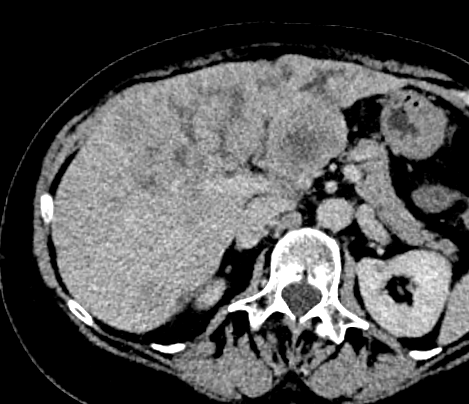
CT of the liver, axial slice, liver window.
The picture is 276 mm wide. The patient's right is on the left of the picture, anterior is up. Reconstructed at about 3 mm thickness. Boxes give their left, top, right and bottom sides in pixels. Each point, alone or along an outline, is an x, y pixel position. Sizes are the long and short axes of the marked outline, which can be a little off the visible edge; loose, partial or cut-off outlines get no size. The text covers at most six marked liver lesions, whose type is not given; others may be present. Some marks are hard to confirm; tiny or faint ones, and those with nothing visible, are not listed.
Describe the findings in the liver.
There are at least four marked areas on this slice; they are parts of at least three liver lesions. (1a) Large slightly hypoattenuating part, in the liver, at (212, 123). (2) Slightly hypoattenuating lesion, 53 by 34 mm, mostly in the left hepatic lobe, within left=270, top=90, right=339, bottom=171. (1b) Mildly hypoattenuating part, in the left hepatic lobe, at (277, 77). (3) Rounded faintly hypoattenuating focal lesion, 15 by 14 mm, in the right lobe, posteriorly, within left=139, top=282, right=161, bottom=307.
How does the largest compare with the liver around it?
Part 1a's attenuation is about 60 HU; the adjacent liver is about 75 HU. It could be a cluster of lesions or two adjacent lesions that have merged.